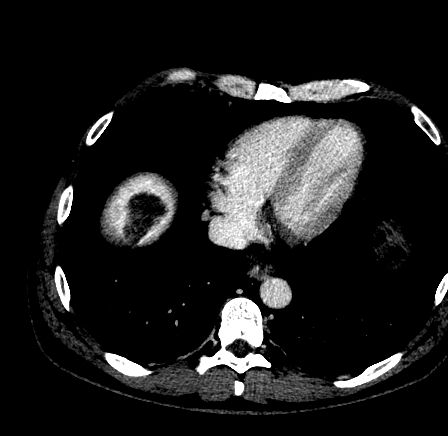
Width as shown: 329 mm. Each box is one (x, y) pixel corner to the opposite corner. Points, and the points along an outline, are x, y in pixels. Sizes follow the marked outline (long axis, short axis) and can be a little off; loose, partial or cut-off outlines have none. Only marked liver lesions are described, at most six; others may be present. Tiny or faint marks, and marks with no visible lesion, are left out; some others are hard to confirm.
CT of the liver with intravenous contrast, portal venous phase, transverse slice, liver window, W 150 L 100.
Findings: A hypoattenuating mass lesion is seen mainly in the right lobe. It is larger on the slices below. Its attenuation is about 35 HU; the adjacent liver is about 130 HU. Its margin is well defined. It lies at (144, 210).
Conclusion: Hypoattenuating mass lesion mainly in the right lobe.